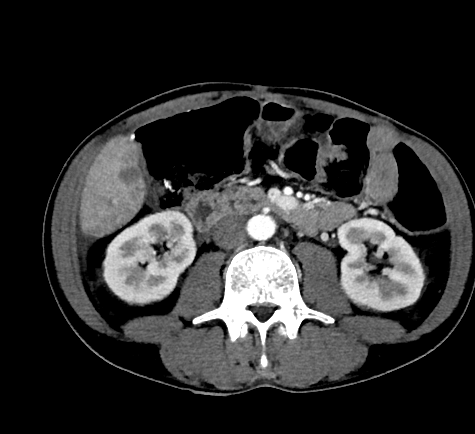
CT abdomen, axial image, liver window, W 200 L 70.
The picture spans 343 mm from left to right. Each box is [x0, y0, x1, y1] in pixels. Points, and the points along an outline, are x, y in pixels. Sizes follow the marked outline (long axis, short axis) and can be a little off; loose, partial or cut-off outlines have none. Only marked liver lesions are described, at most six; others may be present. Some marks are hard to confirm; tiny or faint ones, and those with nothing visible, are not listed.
On this image: A hypoattenuating lesion is seen in the right liver lobe; it measures about 16 by 13 mm on this slice. It is hypoattenuating to the liver parenchyma by about 30 HU (50 versus 80 HU). It lies within [118, 167, 140, 184].
IMPRESSION: Hypoattenuating lesion in the right liver lobe, 1.6 cm on this slice.